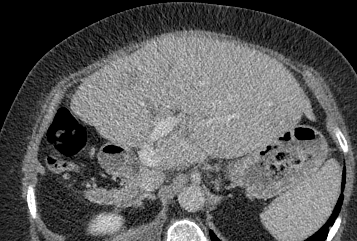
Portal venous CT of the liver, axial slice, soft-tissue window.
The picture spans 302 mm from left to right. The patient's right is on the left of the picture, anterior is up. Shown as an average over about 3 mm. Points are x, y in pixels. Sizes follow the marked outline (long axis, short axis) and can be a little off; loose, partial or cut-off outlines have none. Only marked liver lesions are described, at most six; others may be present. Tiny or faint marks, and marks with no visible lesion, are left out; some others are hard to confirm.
Description: There is a hypoattenuating lesion in the liver. It measures about 70 HU against about 95 HU in the liver around it. Position: (129, 79).
Conclusion: Hypoattenuating lesion in the liver.